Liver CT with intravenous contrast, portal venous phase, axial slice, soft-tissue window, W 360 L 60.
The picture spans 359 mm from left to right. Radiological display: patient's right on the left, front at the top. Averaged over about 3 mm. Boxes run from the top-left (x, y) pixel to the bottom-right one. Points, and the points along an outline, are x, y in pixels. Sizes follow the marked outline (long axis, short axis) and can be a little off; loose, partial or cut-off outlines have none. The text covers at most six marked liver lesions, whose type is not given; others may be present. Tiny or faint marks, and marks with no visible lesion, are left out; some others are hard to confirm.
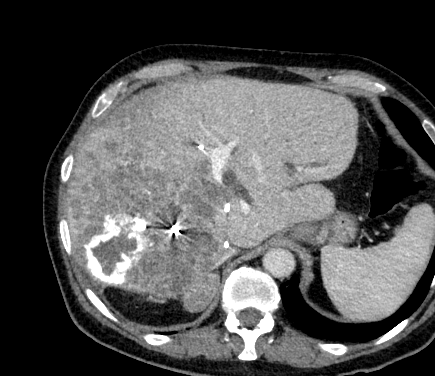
Description: This slice shows a large lobulated heterogeneous lesion mostly in the right hepatic lobe. Its outline is notched, as when neighboring lesions touch. A markedly hyperattenuating focus of over 300 HU lies within it at (93, 264). Position: (141, 245).
Impression: Large lobulated heterogeneous lesion mostly in the right hepatic lobe.